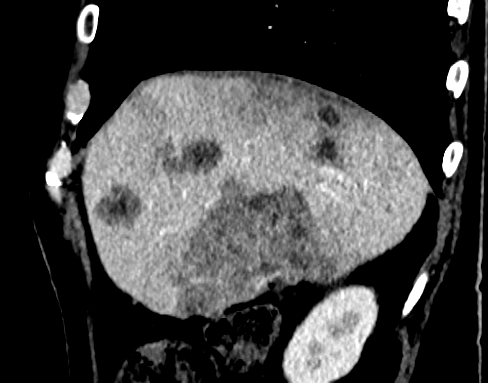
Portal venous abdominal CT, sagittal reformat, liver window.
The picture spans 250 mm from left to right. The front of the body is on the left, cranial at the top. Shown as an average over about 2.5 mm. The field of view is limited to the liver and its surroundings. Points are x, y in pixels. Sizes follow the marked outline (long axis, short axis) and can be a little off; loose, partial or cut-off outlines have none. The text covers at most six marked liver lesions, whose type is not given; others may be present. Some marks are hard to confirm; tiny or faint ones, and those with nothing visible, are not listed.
On this image: This plane shows at least four marked areas, which belong to at least three liver lesions. (1a) 88 by 74 mm hypoattenuating part in the right lobe, subcapsular, at (252, 241). (2) Large hypoattenuating lesion, in the right liver lobe, subcapsular, at (332, 114). (1b) Hypoattenuating part, 33 by 18 mm, in the right lobe, at (200, 157). (3) Rounded hypoattenuating, poorly enhancing focal lesion, 24 by 21 mm, in the right liver lobe, toward the front, at (120, 207). Part 1a is hypoattenuating to the liver parenchyma by about 35 HU (70 versus 105 HU).
Conclusion: Multiple liver lesions in the right lobe. All are hypoattenuating to the liver.